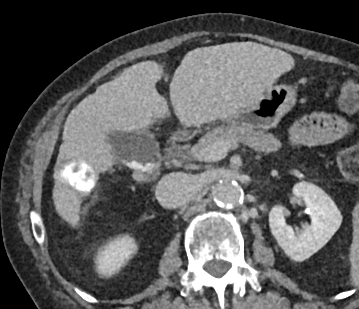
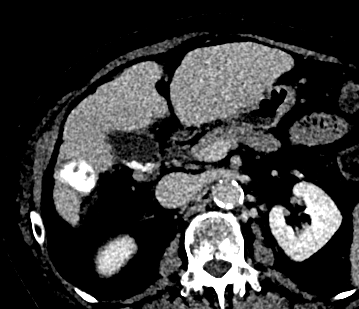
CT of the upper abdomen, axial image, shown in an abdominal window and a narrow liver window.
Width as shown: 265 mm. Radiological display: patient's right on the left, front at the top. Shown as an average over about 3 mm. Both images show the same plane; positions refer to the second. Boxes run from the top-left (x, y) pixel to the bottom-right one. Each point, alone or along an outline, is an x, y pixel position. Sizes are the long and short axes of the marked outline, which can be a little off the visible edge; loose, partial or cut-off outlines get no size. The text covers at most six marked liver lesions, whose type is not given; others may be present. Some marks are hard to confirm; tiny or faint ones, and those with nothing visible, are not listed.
- Findings: A hyperattenuating mass lesion is seen in the right hepatic lobe, subcapsular; it measures about 3.0 x 2.3 cm on this slice.
- Appearance: Its attenuation is about 220 HU; the adjacent liver is about 90 HU. Its attenuation is heterogeneous. It contains markedly hyperattenuating material (over 300 HU) at (81, 185).
- Position: (59, 159) to (96, 192).
- Impression: Hyperattenuating mass lesion, 3.0 cm, in the right hepatic lobe.